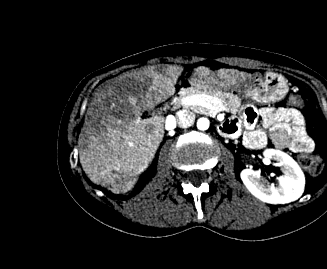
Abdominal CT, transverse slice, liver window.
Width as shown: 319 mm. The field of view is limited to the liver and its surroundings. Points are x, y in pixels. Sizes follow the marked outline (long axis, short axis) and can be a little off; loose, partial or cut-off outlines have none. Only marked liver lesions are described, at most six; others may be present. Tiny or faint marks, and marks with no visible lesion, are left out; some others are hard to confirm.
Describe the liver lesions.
This slice shows four marked areas, which belong to three liver lesions. (1a) Large lobulated hypoattenuating part mostly in the right hepatic lobe, at (118, 105). (2) Round hypoattenuating lesion, 1.0 x 0.9 cm, in the right lobe, at (149, 128). (3) 1.1 x 0.8 cm hypoattenuating lesion in the liver, at (159, 68). (1b) Hypoattenuating part in the right hepatic lobe, toward the back, at (119, 180).
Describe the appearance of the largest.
Part 1a's attenuation is about 70 HU; the adjacent liver is about 105 HU. Its attenuation is heterogeneous, from about 45 to 110 HU. It could be a cluster of lesions or two adjacent lesions that have merged.